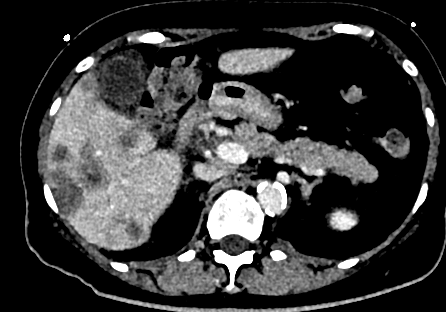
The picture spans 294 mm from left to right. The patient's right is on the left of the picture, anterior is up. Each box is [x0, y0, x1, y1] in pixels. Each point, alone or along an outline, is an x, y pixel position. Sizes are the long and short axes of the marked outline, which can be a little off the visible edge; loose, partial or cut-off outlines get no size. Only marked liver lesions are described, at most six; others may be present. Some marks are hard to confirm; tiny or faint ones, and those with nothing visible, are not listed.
CT of the liver with intravenous contrast, portal venous phase, axial slice, liver window.
- Findings: This slice shows at least three marked liver lesions. (1) Hypoattenuating mass lesion, in the right liver lobe, at (88, 172). (2) Hypoattenuating focal lesion, in the right lobe, toward the back, at (134, 227). It is larger on the slices above. (3) Rounded hypoattenuating, poorly enhancing focal lesion, in the right liver lobe, at (127, 138). It is larger on the slices above.
- Appearance: Lesion 1 measures about 55 HU against about 100 HU in the liver around it. It enhances only in part, measuring from about 30 to 85 HU. It could be a cluster of lesions or two adjacent lesions that have merged.
- Impression: Multiple liver lesions in the right lobe. All are hypoattenuating to the liver.